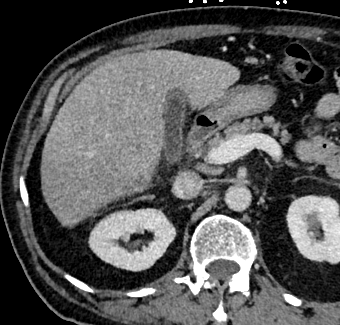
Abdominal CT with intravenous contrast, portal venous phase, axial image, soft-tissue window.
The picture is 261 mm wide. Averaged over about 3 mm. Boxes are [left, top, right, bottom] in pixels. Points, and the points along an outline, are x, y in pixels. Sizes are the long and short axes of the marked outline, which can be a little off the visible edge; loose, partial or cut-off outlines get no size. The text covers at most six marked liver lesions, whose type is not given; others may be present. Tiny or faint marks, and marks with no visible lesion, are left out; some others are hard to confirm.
Poorly enhancing, hypoattenuating lesion in the right liver lobe. This slice passes near its lower end. It measures about 50 HU against about 85 HU in the liver around it. Position: (140, 182).